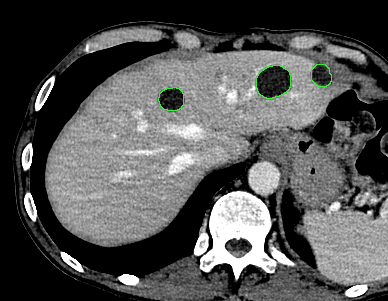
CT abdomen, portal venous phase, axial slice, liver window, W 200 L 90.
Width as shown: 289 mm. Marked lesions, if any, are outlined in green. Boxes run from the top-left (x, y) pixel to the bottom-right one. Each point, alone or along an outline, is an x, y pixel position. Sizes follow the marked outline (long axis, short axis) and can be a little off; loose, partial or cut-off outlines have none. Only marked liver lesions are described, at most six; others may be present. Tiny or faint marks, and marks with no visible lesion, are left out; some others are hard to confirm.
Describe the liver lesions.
Three marked liver lesions are seen on this slice. (1) 2.7 x 2.2 cm round hypoattenuating lesion in the left hepatic lobe, at (273, 81). (2) 1.8 x 1.7 cm round hypoattenuating lesion in the liver, at (172, 99). (3) Hypoattenuating lesion, 1.6 x 1.4 cm, in the left hepatic lobe, at (320, 74).
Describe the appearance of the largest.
Lesion 1's attenuation is about 10 HU; the adjacent liver is about 115 HU. Its margin is well defined.